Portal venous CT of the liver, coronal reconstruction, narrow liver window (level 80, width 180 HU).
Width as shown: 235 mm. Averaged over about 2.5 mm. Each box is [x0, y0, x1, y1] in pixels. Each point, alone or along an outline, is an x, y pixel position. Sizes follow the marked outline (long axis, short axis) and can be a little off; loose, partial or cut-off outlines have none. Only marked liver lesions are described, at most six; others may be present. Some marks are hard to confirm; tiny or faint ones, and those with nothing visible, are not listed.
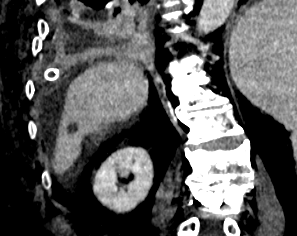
This plane shows a hypoattenuating lesion in the right hepatic lobe, about 11 by 9 mm. Its attenuation is about 30 HU; the adjacent liver is about 90 HU. Its margin is well defined. It lies within [66, 121, 78, 133].